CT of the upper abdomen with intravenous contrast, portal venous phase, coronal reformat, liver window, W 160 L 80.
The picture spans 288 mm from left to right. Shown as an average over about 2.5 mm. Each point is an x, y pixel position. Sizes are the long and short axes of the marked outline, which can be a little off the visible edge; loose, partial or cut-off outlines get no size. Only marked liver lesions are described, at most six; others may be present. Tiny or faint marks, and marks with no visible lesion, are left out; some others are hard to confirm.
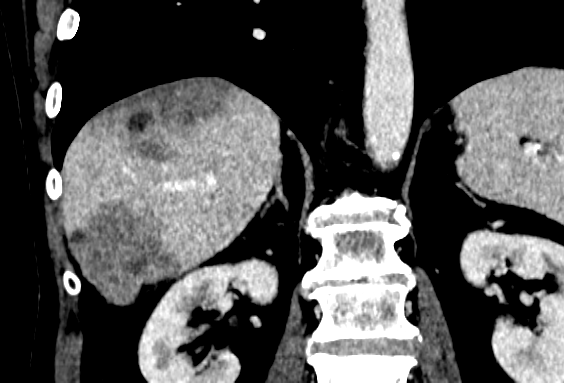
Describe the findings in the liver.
Two focal liver lesions are marked on this plane. (1) 61 x 50 mm hypoattenuating lesion in the right liver lobe, subcapsular, at (121, 249). (2) Hypoattenuating mass lesion in the right liver lobe, abutting the liver capsule, 61 x 34 mm overall, at (183, 104).
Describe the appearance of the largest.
Lesion 1 measures about 70 HU against about 105 HU in the liver around it.